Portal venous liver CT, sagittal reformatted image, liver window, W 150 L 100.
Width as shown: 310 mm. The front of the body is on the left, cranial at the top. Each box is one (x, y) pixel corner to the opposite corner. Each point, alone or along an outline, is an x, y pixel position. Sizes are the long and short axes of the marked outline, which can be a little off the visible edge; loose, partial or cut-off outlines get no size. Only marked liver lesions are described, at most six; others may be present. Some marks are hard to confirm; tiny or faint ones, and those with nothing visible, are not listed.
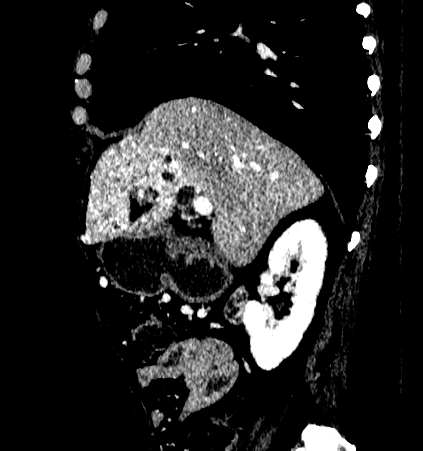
{"findings": "This plane shows a hypoattenuating lesion in the liver. This plane passes near its edge.", "position": "(168, 176).", "impression": "Hypoattenuating lesion in the liver on this plane."}